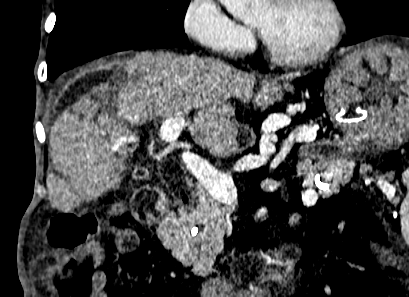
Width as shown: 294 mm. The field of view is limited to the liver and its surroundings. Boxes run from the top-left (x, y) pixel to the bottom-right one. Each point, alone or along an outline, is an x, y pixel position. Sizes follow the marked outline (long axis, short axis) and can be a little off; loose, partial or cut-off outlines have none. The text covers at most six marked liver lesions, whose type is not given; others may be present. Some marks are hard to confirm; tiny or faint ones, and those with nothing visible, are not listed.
CT of the upper abdomen, portal venous phase, coronal reformat, narrow liver window (level 80, width 160 HU).
Findings: There is a hypoattenuating focal lesion in the liver. Location on the image: (243, 135).
Impression: Hypoattenuating focal lesion in the liver on this plane.